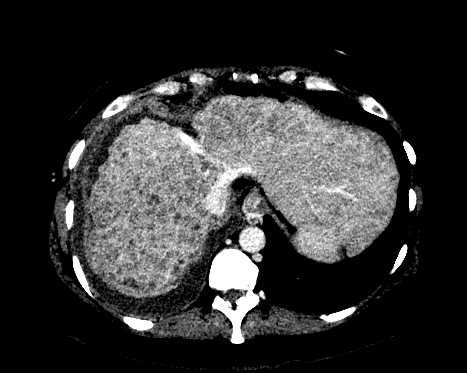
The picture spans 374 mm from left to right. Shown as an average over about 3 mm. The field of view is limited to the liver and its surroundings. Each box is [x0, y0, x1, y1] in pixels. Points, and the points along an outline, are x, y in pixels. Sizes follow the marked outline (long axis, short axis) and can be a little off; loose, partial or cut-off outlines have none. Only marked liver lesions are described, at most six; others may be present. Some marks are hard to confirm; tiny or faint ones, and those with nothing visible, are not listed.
CT of the liver with intravenous contrast, portal venous phase, axial image, liver window, W 160 L 90.
This slice shows at least three marked liver lesions. (1) Large lesion with heterogeneous enhancement mainly in the right lobe, at (149, 251). (2) Mildly hypoattenuating mass lesion in the left lobe, at (221, 113). (3) Hypoattenuating focal lesion, in the liver, at (148, 164). It is larger on the slices below.